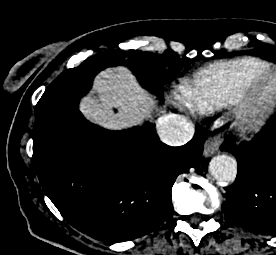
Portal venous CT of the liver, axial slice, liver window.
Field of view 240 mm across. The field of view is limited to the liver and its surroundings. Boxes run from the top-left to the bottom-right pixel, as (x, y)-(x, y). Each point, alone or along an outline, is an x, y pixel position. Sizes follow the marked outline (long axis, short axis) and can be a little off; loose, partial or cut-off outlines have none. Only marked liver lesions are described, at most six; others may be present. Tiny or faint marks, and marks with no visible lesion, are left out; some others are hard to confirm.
- Findings: Hypoattenuating focal lesion in the right lobe, about 6 mm. At this size it is too small to characterize.
- Position: (112, 107)-(117, 113).
- Impression: Hypoattenuating focal lesion in the right lobe, up to 6 mm here.